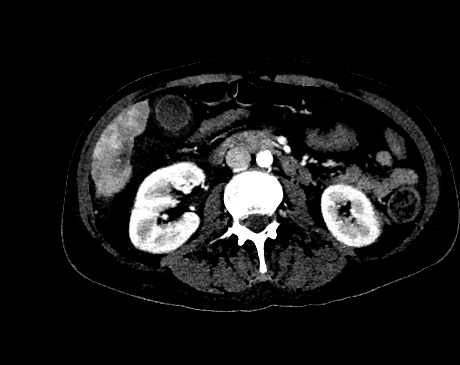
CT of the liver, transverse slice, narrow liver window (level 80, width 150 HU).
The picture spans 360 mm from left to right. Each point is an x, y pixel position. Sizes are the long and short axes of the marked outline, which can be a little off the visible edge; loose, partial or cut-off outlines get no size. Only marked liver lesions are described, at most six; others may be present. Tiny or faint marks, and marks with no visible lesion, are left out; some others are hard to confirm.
A hypoattenuating mass is seen in the right lobe. This slice passes near its lower end. It measures about 70 HU against about 90 HU in the liver around it. Its outline is notched, as when neighboring lesions touch. It lies at (112, 166).